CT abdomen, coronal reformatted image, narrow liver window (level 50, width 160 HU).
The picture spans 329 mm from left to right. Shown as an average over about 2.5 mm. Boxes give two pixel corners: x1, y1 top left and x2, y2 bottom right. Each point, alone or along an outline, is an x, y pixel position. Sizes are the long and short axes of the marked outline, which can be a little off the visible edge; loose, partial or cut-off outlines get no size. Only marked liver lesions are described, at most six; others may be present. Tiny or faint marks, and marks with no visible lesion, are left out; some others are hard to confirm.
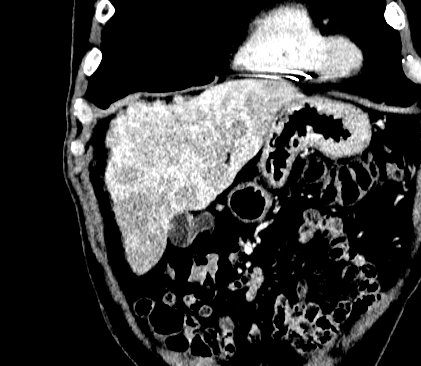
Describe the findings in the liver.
There are at least three marked areas on this plane; they are parts of at least two liver lesions. (1a) Large part in the liver, at (158, 139). (1b) 24 x 18 mm ovoid hypoattenuating part mainly in the right lobe, within x1=111 y1=164 x2=140 y2=186. (2) Lesion in the left hepatic lobe, at (253, 102).
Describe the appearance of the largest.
Part 1a could be a cluster of lesions or two adjacent lesions that have merged.